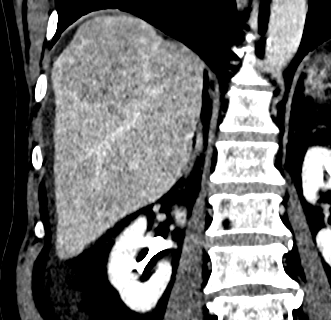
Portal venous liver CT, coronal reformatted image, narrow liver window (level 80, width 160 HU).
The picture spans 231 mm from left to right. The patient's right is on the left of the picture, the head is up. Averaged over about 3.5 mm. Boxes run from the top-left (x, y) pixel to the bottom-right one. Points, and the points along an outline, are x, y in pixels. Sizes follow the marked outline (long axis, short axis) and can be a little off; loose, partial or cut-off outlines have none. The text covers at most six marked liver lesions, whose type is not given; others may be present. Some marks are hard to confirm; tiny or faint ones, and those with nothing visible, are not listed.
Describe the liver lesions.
There is a heterogeneously enhancing lesion in the right hepatic lobe, measuring about 75 by 63 mm.
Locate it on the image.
It lies within (60, 16) to (154, 102).